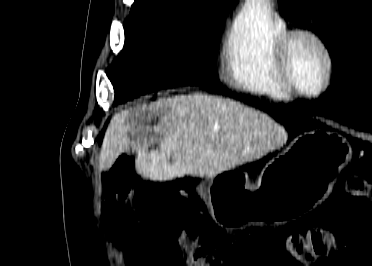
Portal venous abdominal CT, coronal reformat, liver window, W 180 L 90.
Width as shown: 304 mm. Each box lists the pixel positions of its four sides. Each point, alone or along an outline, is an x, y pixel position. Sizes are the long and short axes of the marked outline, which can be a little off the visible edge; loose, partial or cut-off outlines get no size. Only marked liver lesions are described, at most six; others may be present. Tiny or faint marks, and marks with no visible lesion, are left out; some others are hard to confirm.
FINDINGS: Two focal liver lesions are marked on this plane. (1) Hypoattenuating lesion, mainly in the right lobe, at (146, 127). (2) 6 mm hypoattenuating lesion in the liver, within left=168, top=156, right=174, bottom=161. Lesion 2 is too small to characterize. Lesion 1's attenuation is about 85 HU; the adjacent liver is about 115 HU.
Conclusion: Multiple liver lesions.